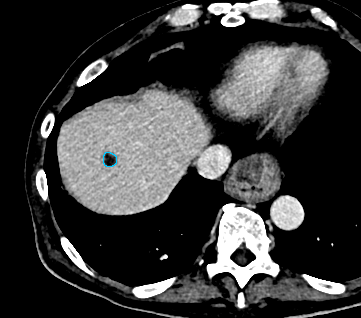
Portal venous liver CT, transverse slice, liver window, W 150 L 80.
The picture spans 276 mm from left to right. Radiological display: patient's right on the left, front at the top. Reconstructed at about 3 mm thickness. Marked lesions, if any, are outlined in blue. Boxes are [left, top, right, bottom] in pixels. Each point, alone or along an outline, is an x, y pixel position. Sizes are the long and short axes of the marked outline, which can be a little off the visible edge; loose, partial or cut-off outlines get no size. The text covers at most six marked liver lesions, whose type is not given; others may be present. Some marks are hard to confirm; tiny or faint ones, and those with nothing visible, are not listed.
A rounded hypoattenuating focal lesion is seen in the right lobe; it measures about 10 by 10 mm on this slice. Its attenuation is about 15 HU; the adjacent liver is about 105 HU. It is well defined.